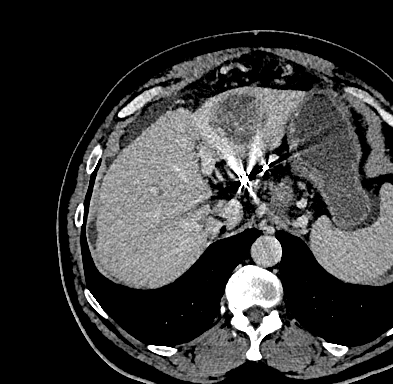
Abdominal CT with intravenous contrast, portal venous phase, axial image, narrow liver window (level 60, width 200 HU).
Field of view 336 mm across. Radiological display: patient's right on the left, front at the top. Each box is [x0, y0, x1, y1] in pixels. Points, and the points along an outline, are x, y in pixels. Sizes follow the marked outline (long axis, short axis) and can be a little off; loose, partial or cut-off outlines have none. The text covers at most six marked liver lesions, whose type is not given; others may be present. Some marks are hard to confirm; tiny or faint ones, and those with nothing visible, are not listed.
There is a round poorly enhancing, hypoattenuating mass in the left liver lobe, measuring about 49 by 44 mm. It is hypoattenuating to the liver parenchyma by about 45 HU (45 versus 90 HU). Its bounding box is [210, 93, 266, 143].